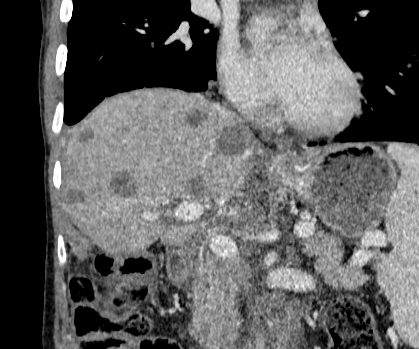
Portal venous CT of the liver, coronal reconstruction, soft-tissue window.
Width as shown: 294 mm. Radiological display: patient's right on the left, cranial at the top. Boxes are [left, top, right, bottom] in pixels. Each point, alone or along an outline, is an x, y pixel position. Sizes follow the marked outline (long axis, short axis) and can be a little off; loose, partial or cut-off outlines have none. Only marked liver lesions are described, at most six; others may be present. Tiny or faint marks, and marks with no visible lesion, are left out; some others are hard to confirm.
FINDINGS: This plane shows six marked areas, which belong to five liver lesions. (1a) Hypoattenuating, poorly enhancing part, in the liver, at (235, 139). (2) Hypoattenuating lesion, 2.0 x 1.7 cm, in the right lobe, within [112, 171, 136, 197]. (1b) Hypoattenuating, poorly enhancing part in the right lobe, at (198, 187). (3) Oval hypoattenuating lesion, 1.5 x 1.2 cm, in the liver, within [187, 110, 207, 126]. (4) Oval hypoattenuating lesion in the right lobe, at (73, 196). Only its margin lies in this plane. (5) 1.2 x 1.0 cm hypoattenuating lesion in the right liver lobe, within [78, 128, 93, 142]. Part 1a measures about 45 HU against about 95 HU in the liver around it.
IMPRESSION: Multiple liver lesions. All are hypoattenuating to the liver.